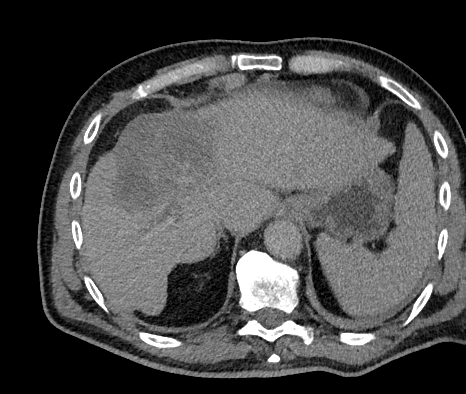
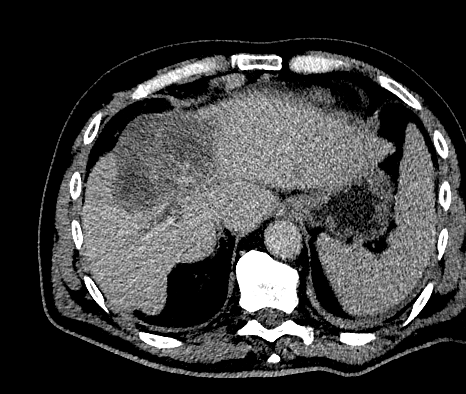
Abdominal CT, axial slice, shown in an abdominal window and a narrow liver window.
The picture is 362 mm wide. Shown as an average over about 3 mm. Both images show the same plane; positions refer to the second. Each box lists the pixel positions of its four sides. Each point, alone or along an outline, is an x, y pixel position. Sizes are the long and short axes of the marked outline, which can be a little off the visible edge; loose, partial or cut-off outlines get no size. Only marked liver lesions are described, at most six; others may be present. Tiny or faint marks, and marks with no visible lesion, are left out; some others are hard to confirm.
Description: A hypoattenuating mass is seen mainly in the right lobe; it measures about 99 by 69 mm on this slice. It is hypoattenuating to the liver parenchyma by about 25 HU (40 versus 65 HU). Position: left=111, top=115, right=216, bottom=211.
IMPRESSION: Hypoattenuating mass, 9.9 cm, mainly in the right lobe.